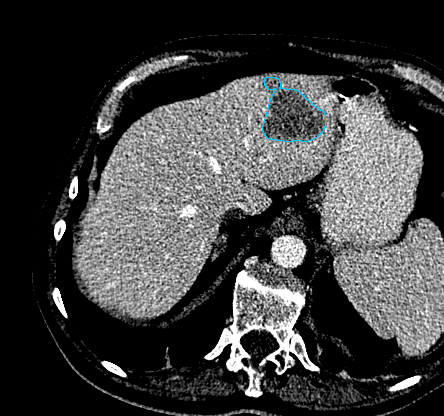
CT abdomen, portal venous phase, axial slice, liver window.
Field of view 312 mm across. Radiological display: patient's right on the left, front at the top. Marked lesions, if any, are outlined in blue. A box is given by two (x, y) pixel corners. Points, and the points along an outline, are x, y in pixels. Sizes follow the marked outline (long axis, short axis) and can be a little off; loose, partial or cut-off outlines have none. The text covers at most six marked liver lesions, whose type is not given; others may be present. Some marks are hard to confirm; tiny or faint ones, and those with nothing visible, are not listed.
Lobulated hypoattenuating mass lesion in the left liver lobe, about 54 by 38 mm overall. It is hypoattenuating to the liver parenchyma by about 45 HU (70 versus 115 HU). It may consist of adjoining lesions.